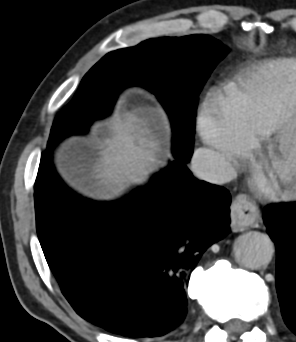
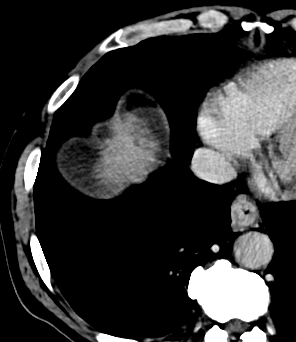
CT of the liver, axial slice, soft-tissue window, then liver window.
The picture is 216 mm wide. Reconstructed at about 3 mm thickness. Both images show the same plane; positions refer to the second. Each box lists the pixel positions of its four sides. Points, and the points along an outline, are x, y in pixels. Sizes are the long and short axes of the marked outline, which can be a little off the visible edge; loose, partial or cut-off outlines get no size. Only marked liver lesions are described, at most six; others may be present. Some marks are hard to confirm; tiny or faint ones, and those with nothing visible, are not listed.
Description: A hypoattenuating lesion is seen in the liver. Its attenuation is about 60 HU; the adjacent liver is about 80 HU. Position: (144, 141).
Summary: Hypoattenuating lesion in the liver on this slice.